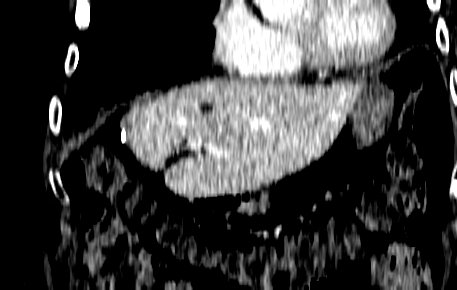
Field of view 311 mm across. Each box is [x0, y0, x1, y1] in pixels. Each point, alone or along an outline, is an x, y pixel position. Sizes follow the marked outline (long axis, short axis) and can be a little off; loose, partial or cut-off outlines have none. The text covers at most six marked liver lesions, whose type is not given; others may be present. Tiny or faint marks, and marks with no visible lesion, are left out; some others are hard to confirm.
CT of the upper abdomen, coronal reformat, narrow liver window (level 100, width 150 HU).
Findings: There is a hypoattenuating lesion in the liver, measuring about 9 mm. It is too small to characterize. Outline: 200,103 210,103 211,109 209,110 209,113 201,113.
Conclusion: Hypoattenuating lesion in the liver, 9 mm on this plane.